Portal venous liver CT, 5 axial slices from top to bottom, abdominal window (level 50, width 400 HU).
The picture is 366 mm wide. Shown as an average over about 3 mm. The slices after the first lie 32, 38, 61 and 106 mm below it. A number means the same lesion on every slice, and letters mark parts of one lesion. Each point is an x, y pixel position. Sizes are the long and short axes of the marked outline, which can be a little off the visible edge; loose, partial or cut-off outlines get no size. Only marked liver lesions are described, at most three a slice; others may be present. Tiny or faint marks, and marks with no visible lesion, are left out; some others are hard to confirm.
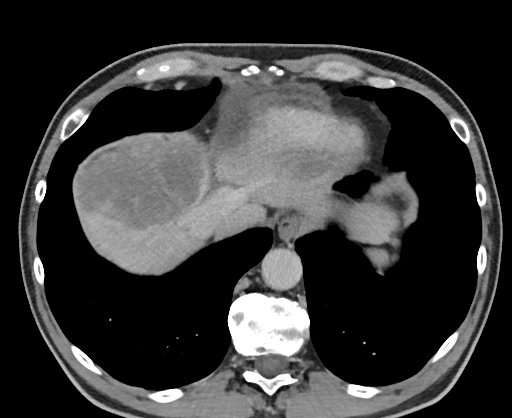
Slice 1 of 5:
(1) Poorly enhancing, hypoattenuating lesion mostly in the right hepatic lobe, about 9.3 x 6.5 cm. Its attenuation is about 50 HU; the adjacent liver is about 100 HU.
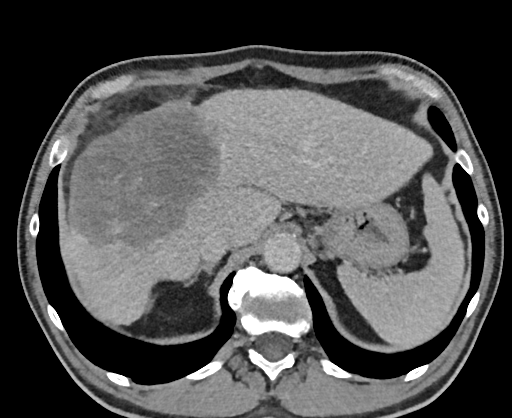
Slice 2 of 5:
(1) This slice shows an oval hypoattenuating, poorly enhancing mass mainly in the right lobe, subcapsular, about 12.1 x 8.6 cm. It measures about 40 HU against about 90 HU in the liver around it.
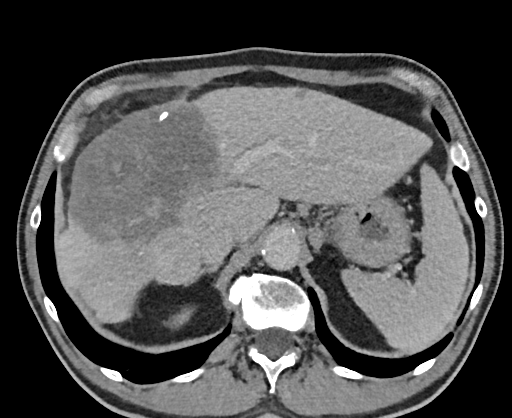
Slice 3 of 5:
Two marked liver lesions are seen on this slice. (1) Ovoid hypoattenuating lesion, 12.0 x 8.6 cm, mostly in the right hepatic lobe, subcapsular, at (131, 184). (2) Hypoattenuating lesion, 0.8 x 0.6 cm, in the left hepatic lobe, at (300, 94). Lesion 2 is too small to characterize. Lesion 1 is hypoattenuating to the liver parenchyma by about 50 HU (40 versus 90 HU). A markedly hyperattenuating focus of over 500 HU lies within it.
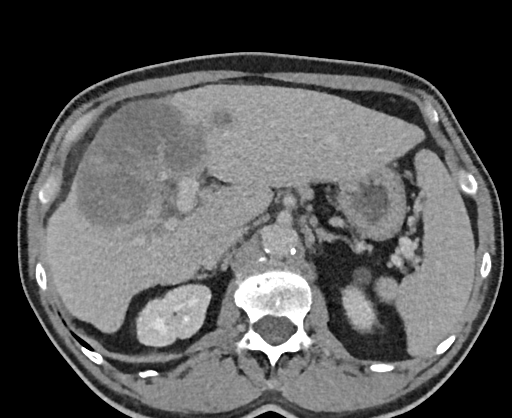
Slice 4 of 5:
Two focal liver lesions are marked on this slice. (1) Poorly enhancing, hypoattenuating lesion, 10.6 x 6.9 cm, mostly in the right hepatic lobe, abutting the liver capsule, at (119, 180). (3) Poorly enhancing, hypoattenuating focal lesion, 1.6 x 1.5 cm, in the left liver lobe, at (221, 119). Lesion 1 is hypoattenuating to the liver parenchyma by about 45 HU (45 versus 90 HU).
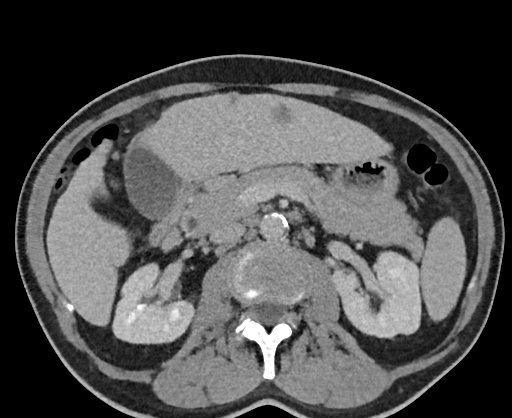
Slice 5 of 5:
Two focal liver lesions are marked on this slice. (4) 1.6 x 1.5 cm round hypoattenuating, poorly enhancing lesion in the left hepatic lobe, at (282, 114). (5) 0.7 x 0.5 cm hypoattenuating focal lesion in the left liver lobe, at (233, 99). At this size, lesion 5 is too small to characterize. Lesion 4's attenuation is about 55 HU; the adjacent liver is about 100 HU.
Summary: These slices show five marked liver lesions in both lobes. The largest spans 108 mm transverse, 105 mm anteroposterior and 115 mm craniocaudal, volume about 540 mL.